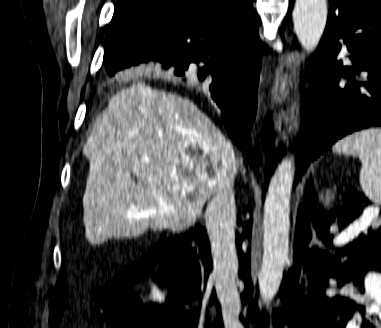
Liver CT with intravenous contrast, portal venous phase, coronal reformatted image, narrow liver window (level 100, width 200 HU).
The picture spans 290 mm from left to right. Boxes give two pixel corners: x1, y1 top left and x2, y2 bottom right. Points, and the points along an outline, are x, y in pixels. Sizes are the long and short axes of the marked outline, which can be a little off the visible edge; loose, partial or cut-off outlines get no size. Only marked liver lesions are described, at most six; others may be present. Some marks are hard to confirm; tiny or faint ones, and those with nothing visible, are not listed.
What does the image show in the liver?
Two focal liver lesions are marked on this plane. (1) Lobulated hypoattenuating mass in the right hepatic lobe, at (201, 166). (2) 0.9 x 0.6 cm hypoattenuating lesion in the right liver lobe, within x1=131 y1=173 x2=139 y2=183. Lesion 2 is too small to characterize.
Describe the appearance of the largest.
Lesion 1 measures about 110 HU against about 135 HU in the liver around it. It shows heterogeneous contrast enhancement, from about 70 to 155 HU. It may consist of adjoining lesions.